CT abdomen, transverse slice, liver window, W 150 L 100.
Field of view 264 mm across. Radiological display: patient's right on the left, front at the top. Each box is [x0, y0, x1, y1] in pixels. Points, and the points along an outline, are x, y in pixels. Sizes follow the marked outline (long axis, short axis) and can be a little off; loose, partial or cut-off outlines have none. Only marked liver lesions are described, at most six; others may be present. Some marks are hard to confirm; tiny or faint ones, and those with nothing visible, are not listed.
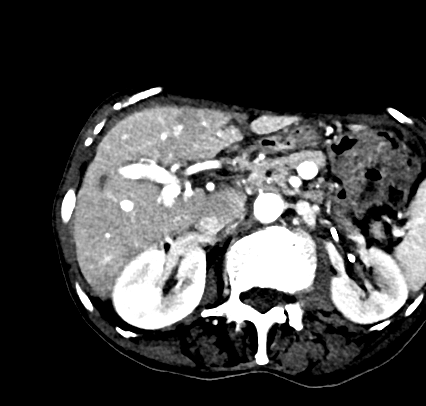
On this image: An oval hypoattenuating focal lesion is seen in the right hepatic lobe; it measures about 10 by 8 mm on this slice. Its attenuation is about 80 HU; the adjacent liver is about 125 HU. It lies within [96, 173, 108, 189].
Conclusion: Oval hypoattenuating focal lesion, 1.0 cm, in the right hepatic lobe.